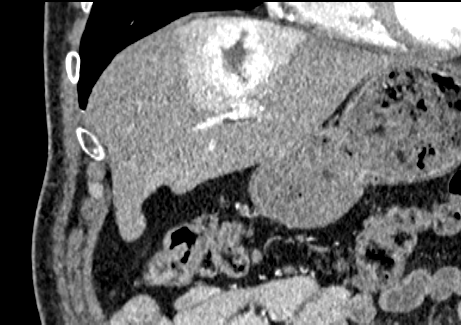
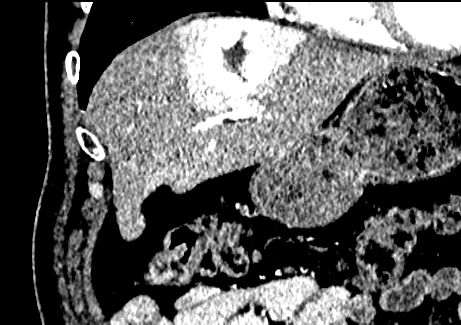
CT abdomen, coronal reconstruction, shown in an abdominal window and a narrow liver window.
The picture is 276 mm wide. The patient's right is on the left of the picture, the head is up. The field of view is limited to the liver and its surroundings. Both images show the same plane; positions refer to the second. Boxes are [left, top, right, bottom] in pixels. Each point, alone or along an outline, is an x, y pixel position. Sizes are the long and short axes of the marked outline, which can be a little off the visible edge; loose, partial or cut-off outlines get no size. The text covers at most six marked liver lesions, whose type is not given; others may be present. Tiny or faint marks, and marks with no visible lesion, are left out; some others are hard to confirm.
There is a large heterogeneous mass in the liver. Location on the image: (226, 56).